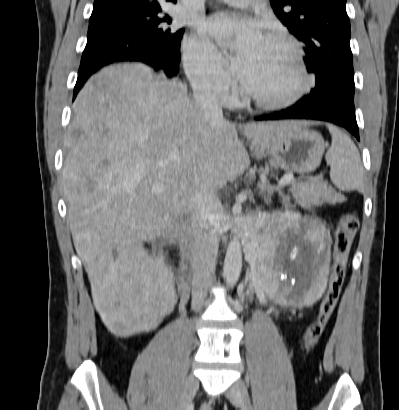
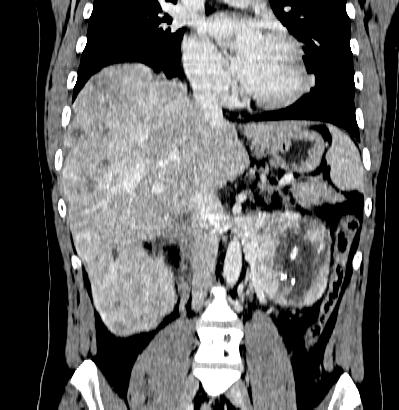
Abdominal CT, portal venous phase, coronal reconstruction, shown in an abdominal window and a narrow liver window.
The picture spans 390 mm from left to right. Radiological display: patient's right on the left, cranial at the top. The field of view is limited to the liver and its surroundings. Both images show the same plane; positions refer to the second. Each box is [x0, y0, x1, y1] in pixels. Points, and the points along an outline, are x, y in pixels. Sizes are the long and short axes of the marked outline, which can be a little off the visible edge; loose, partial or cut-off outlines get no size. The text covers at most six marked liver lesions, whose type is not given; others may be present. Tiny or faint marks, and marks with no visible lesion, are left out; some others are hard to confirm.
FINDINGS: Large lobulated almost isoattenuating mass in the right lobe. It could be a cluster of lesions or two adjacent lesions that have merged. It lies at (112, 117).
IMPRESSION: Large lobulated almost isoattenuating mass in the right lobe.